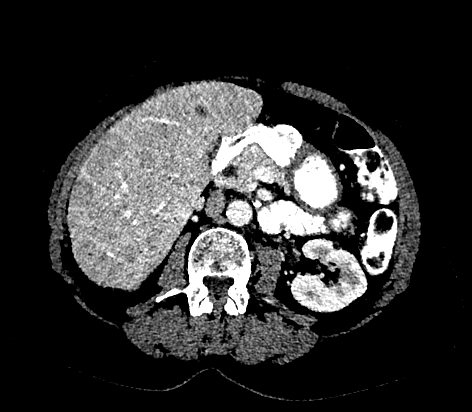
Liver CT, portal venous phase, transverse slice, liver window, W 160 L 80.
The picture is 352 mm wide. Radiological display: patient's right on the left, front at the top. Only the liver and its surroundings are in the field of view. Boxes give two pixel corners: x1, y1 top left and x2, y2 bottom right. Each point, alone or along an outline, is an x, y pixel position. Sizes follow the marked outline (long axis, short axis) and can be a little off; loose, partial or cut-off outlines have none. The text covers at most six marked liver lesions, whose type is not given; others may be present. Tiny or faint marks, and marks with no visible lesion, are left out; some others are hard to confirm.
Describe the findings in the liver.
This slice shows at least two marked liver lesions. (1) Faintly hypoattenuating lesion, mostly in the right hepatic lobe, at (109, 148). (2) Hypoattenuating lesion, 9 x 7 mm, in the left hepatic lobe, within x1=196 y1=106 x2=205 y2=115.
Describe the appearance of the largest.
Lesion 1 is hypoattenuating to the liver parenchyma by about 10 HU (90 versus 100 HU).